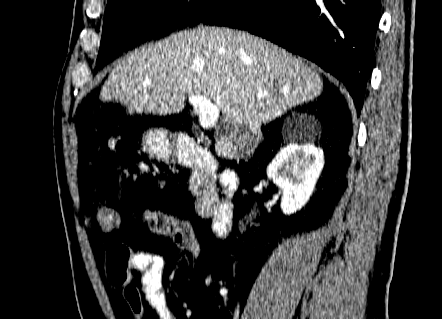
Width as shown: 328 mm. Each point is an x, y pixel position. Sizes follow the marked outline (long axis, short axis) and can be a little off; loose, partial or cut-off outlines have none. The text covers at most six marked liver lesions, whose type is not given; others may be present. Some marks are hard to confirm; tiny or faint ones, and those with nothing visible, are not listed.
Abdominal CT with intravenous contrast, portal venous phase, sagittal reconstruction, liver window.
Description: Two marked liver lesions are seen on this plane. (1) Hypoattenuating lesion mainly in the right lobe, abutting the liver capsule, at (239, 139). (2) Poorly enhancing, hypoattenuating focal lesion, in the right lobe, at (275, 91). This plane passes near its edge. Lesion 1 measures about 55 HU against about 90 HU in the liver around it. It enhances only in part, measuring from about 25 to 95 HU.
IMPRESSION: Two liver lesions in the right lobe on this plane.